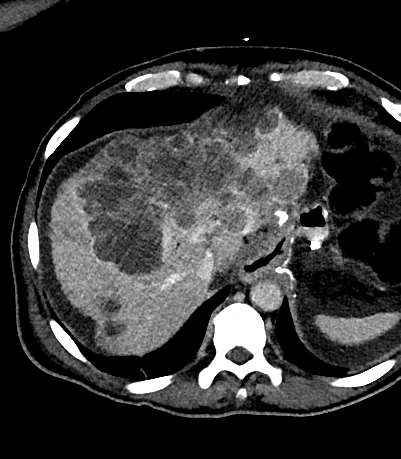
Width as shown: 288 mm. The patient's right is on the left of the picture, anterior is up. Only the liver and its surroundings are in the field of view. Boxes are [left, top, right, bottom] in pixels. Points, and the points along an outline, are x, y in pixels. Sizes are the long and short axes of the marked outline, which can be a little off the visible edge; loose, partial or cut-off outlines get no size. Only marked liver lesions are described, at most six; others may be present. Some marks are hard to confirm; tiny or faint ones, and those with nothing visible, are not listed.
CT of the upper abdomen, portal venous phase, axial image, liver window.
FINDINGS: Two focal liver lesions are marked on this slice. (1) Hypoattenuating lesion, 16.6 x 8.6 cm overall, in the liver, within [79, 102, 305, 274]. (2) Hypoattenuating lesion, in the right liver lobe, posteriorly, at (101, 319). Lesion 1 measures about 55 HU against about 105 HU in the liver around it. It enhances only in part, measuring from about 30 to 90 HU. It could be a cluster of lesions or two adjacent lesions that have merged.
IMPRESSION: Multiple liver lesions in both lobes, up to 16.6 cm here.